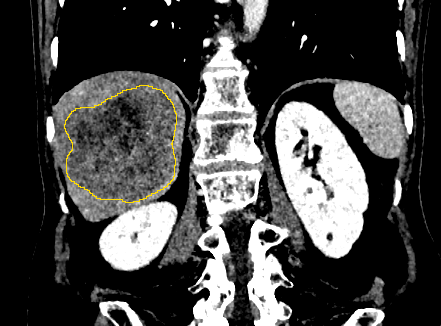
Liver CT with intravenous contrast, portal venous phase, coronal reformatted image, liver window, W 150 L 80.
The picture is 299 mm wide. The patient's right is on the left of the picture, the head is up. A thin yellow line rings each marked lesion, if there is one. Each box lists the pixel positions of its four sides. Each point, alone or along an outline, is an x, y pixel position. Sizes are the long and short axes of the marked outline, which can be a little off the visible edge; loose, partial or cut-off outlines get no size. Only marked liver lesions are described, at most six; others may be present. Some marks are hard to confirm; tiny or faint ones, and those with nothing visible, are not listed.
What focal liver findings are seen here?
Hypoattenuating lesion in the right lobe, about 86 x 76 mm.
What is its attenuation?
It measures about 55 HU against about 80 HU in the liver around it. It is partially enhancing, ranging from about 20 to 80 HU.